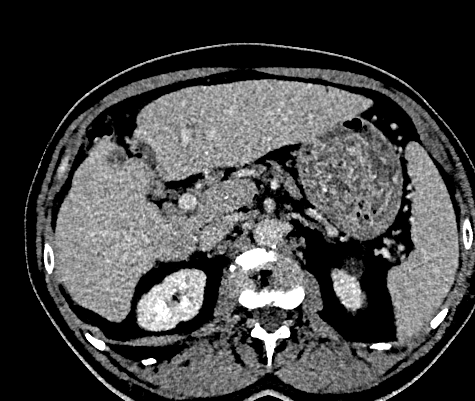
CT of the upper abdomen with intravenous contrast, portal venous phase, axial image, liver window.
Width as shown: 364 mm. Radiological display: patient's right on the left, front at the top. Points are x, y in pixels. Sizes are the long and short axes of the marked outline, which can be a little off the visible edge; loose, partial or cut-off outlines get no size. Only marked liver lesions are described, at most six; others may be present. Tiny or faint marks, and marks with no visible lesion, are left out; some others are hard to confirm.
On this image: A poorly enhancing, hypoattenuating lesion is seen in the right hepatic lobe. It is larger on the slices above. It measures about 45 HU against about 95 HU in the liver around it. Position: (116, 157).
Impression: Poorly enhancing, hypoattenuating lesion in the right hepatic lobe.